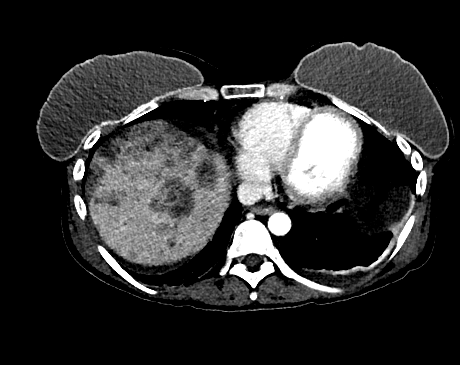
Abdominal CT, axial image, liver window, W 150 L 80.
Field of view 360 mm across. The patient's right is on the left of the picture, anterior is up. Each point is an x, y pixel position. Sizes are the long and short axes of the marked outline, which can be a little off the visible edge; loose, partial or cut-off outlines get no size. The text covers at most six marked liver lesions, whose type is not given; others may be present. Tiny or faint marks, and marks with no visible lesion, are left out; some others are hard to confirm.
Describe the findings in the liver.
This slice shows at least four marked liver lesions. (1) Large hypoattenuating mass lesion mainly in the right lobe, at (176, 199). (2) 14 by 11 mm hypoattenuating focal lesion in the right lobe, at (109, 151). (3) Hypoattenuating lesion, in the right hepatic lobe, at (96, 173). (4) 6 mm hypoattenuating focal lesion in the right lobe, posteriorly, at (171, 242). Lesion 4 is too small to characterize.
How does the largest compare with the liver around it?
Lesion 1 measures about 60 HU against about 85 HU in the liver around it. It may consist of adjoining lesions.